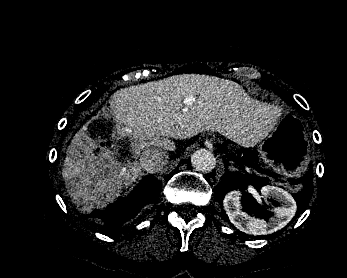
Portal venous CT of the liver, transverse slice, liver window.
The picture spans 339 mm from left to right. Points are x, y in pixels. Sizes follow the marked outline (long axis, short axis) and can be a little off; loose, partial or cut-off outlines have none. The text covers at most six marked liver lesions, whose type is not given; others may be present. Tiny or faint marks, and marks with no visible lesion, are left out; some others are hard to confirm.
FINDINGS: There is a hypoattenuating, poorly enhancing mass mainly in the right lobe, measuring about 5.9 x 2.9 cm overall. It measures about 45 HU against about 100 HU in the liver around it. It could be a cluster of lesions or two adjacent lesions that have merged.
Impression: Hypoattenuating, poorly enhancing mass, 5.9 cm, mainly in the right lobe.